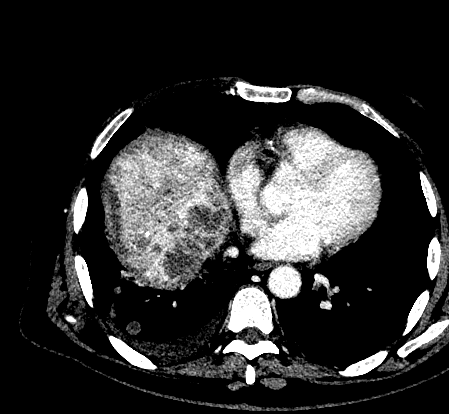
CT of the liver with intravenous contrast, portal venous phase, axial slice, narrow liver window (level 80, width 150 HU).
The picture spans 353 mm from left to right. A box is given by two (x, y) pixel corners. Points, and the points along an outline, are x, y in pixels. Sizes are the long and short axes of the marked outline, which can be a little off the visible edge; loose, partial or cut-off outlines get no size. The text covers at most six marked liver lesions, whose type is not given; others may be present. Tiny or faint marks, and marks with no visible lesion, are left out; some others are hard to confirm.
One marked liver lesion appears as two separate parts on this slice. (1a) Large heterogeneous part mostly in the right hepatic lobe, at (162, 234). (1b) Hypoattenuating part in the right liver lobe, at (116, 171). Part 1a is heterogeneous, ranging from about 45 to 125 HU. It contains markedly hyperattenuating material (over 500 HU) at (147, 233).